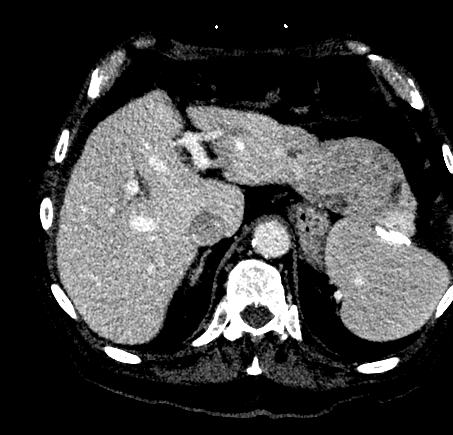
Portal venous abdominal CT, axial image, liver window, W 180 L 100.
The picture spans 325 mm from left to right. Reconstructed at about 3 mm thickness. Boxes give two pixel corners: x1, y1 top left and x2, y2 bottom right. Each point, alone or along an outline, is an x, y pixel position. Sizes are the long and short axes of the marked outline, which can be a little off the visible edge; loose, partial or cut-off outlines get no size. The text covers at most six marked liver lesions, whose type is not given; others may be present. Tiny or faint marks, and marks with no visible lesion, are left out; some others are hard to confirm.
{"findings": "Two marked liver lesions are seen on this slice. (1) Large slightly hypoattenuating mass lesion, mainly in the left lobe, subcapsular, at (365, 181). (2) Hypoattenuating lesion, 0.9 cm, in the left liver lobe, outline 290,148 295,148 299,151 293,158 287,154 287,151. At this size, lesion 2 is too small to characterize.", "appearance": "Lesion 1 is hypoattenuating to the liver parenchyma by about 10 HU (105 versus 115 HU).", "impression": "Multiple liver lesions in the left lobe."}